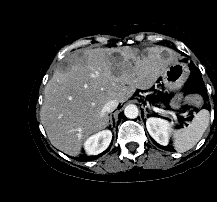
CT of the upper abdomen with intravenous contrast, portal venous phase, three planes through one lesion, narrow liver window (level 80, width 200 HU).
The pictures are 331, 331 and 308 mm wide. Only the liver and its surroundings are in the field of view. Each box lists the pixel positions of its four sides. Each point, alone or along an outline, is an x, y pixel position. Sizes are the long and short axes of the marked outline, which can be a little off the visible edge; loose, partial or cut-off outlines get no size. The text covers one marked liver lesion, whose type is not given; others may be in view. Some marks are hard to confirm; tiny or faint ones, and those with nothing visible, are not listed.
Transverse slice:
There is a rounded hypoattenuating lesion in the left liver lobe, measuring about 17 x 15 mm. It measures about 60 HU against about 85 HU in the liver around it. Location on the image: left=159, top=50, right=169, bottom=59.
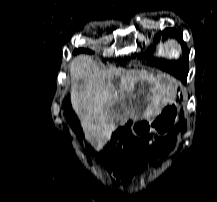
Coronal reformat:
17 x 14 mm. Position: left=159, top=76, right=169, bottom=86.
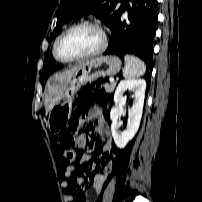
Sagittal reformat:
16 x 15 mm. Position: left=50, top=76, right=59, bottom=86.
Summary: The lesion spans 17 mm transverse, 15 mm anteroposterior and 16 mm craniocaudal, volume about 1.8 mL.